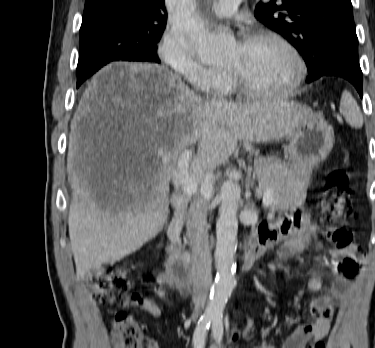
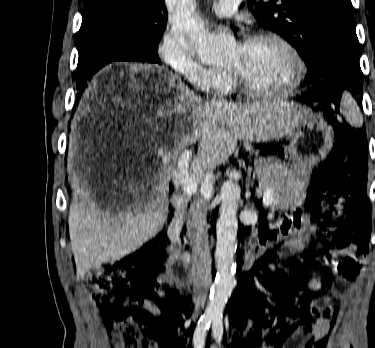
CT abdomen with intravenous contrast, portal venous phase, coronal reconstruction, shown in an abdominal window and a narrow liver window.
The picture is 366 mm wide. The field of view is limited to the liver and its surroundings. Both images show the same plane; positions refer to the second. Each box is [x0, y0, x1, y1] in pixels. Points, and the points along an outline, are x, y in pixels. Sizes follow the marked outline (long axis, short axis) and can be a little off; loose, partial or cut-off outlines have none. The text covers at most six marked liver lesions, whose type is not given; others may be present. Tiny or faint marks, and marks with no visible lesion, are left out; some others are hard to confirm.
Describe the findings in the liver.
Large hypoattenuating, poorly enhancing lesion mainly in the right lobe, subcapsular.
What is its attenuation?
It measures about 35 HU against about 85 HU in the liver around it.
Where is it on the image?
Position: (134, 111).